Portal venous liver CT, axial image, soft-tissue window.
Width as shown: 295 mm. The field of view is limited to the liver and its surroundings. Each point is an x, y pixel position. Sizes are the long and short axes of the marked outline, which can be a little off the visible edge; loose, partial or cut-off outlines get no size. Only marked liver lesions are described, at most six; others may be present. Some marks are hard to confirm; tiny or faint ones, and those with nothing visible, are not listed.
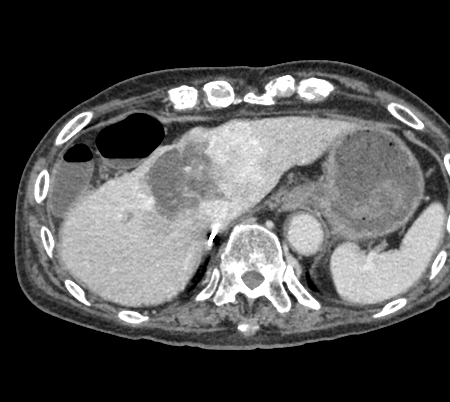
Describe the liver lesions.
There is a large heterogeneously enhancing lesion in the liver, abutting the liver capsule.
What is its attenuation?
It enhances only in part, measuring from about 25 to 185 HU.
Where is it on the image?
Location on the image: (211, 174).